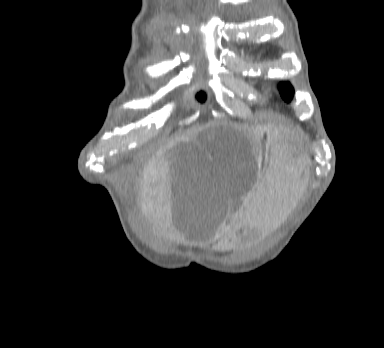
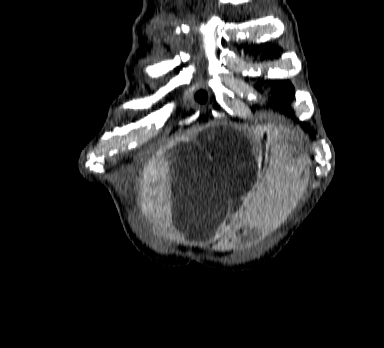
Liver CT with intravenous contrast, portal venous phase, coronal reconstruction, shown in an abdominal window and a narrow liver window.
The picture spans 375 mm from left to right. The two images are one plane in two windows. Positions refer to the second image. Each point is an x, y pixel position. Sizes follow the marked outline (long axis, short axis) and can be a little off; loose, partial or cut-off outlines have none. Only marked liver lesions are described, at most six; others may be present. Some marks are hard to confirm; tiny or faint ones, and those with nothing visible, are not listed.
Two focal liver lesions are marked on this plane. (1) Large hypoattenuating mass lesion in the left hepatic lobe, at (208, 178). (2) Hypoattenuating lesion, 20 x 17 mm, in the left lobe, at (246, 233). Lesion 1's attenuation is about 35 HU; the adjacent liver is about 90 HU. It is partially enhancing, ranging from about 25 to 90 HU.